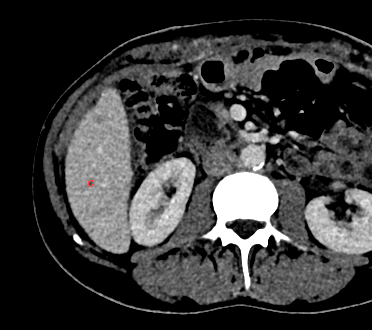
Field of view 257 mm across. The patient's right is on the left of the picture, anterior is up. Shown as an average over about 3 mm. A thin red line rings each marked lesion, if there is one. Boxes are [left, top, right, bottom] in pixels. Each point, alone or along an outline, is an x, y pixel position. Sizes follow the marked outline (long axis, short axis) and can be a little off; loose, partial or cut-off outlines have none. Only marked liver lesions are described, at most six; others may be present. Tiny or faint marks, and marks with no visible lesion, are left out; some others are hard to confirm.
Abdominal CT with intravenous contrast, portal venous phase, transverse slice, liver window, W 180 L 90.
Hypoattenuating lesion in the right liver lobe, about 0.3 cm. It is too small to characterize.